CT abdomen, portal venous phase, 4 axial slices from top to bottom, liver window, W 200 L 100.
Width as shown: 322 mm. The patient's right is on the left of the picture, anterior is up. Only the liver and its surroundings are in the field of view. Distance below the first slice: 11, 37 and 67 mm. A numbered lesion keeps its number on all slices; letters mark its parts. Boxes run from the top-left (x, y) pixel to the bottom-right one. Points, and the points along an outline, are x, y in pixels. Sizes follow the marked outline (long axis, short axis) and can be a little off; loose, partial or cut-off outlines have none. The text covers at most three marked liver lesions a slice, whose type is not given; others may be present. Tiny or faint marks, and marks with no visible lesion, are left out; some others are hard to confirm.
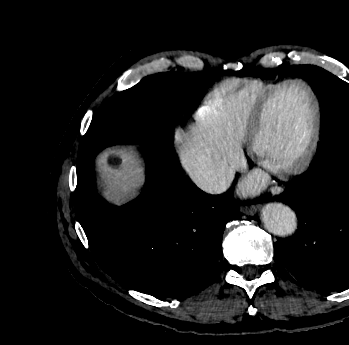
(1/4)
(1) A rounded hypoattenuating lesion is seen in the right lobe; it measures about 14 by 12 mm on this slice. It is hypoattenuating to the liver parenchyma by about 75 HU (20 versus 95 HU). It is well circumscribed. Location on the image: (107, 155) to (121, 167).
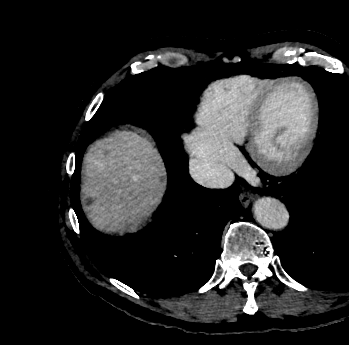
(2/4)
(2) There is a hypoattenuating lesion in the right hepatic lobe, measuring about 9 mm. At this size it is too small to characterize. It lies within (84, 197) to (93, 205).
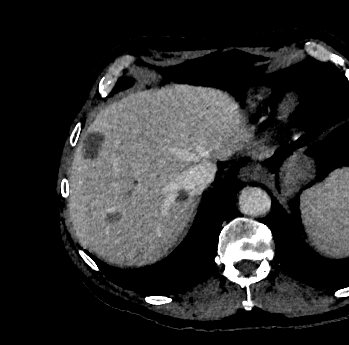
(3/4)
At least three marked liver lesions are seen on this slice. (3) Oval poorly enhancing, hypoattenuating lesion, in the right liver lobe, at (92, 142). It is larger on the slices below. (4) 14 by 10 mm ovoid hypoattenuating lesion in the right liver lobe, within (106, 212) to (120, 223). (5) Rounded hypoattenuating, poorly enhancing lesion, 12 by 11 mm, in the right liver lobe, within (176, 190) to (187, 201). Lesion 3 measures about 50 HU against about 105 HU in the liver around it.
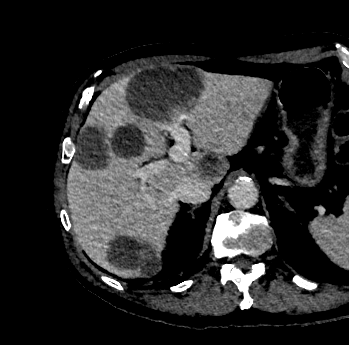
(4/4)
This slice shows four marked liver lesions. (6) Ovoid poorly enhancing, hypoattenuating lesion, 74 by 55 mm, in the liver, within (126, 63) to (203, 121). (3) Lobulated poorly enhancing, hypoattenuating lesion in the right hepatic lobe, 68 by 42 mm overall, within (74, 125) to (145, 169). (7) Oval hypoattenuating, poorly enhancing mass, 52 by 33 mm, in the right hepatic lobe, toward the back, within (107, 236) to (159, 275). Lesion 6's attenuation is about 40 HU; the adjacent liver is about 105 HU.
Conclusion: The scan holds more than 15 marked liver lesions in both lobes. The largest has a longest axial diameter of 88 mm over all slices, spans 71 mm from top to bottom and holds about 120 mL.